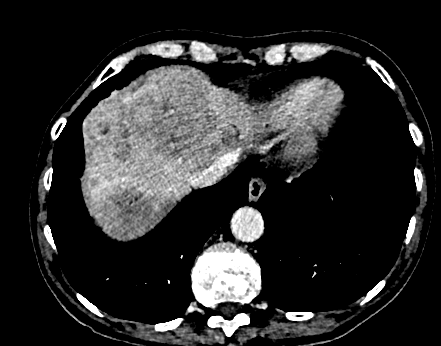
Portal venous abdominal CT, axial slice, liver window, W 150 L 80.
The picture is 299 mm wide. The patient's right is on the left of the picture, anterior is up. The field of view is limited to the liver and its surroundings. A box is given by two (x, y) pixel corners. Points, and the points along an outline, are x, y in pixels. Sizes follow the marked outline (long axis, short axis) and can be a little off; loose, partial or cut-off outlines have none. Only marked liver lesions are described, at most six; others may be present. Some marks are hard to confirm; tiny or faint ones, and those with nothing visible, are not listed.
{"findings": "This slice shows six marked areas, which belong to two liver lesions. (1a) Lobulated slightly hypoattenuating part in the liver, at (175, 135). It is larger on the slices below. (1b) Hypoattenuating part, in the right hepatic lobe, at (128, 202). It is larger on the slices below. (2) Hypoattenuating lesion in the left hepatic lobe, at (231, 138). (1c) Hypoattenuating part mostly in the right hepatic lobe, at (123, 150). It is larger on the slices below. (1d) Hypoattenuating part, in the right lobe, at (104, 129). It is larger on the slices below. (1e) Hypoattenuating part in the liver, at (166, 108). It is larger on the slices below.", "appearance": "Part 1a is hypoattenuating to the liver parenchyma by about 15 HU (80 versus 95 HU). It could be a cluster of lesions or two adjacent lesions that have merged.", "impression": "Multiple liver lesions in both lobes. All are hypoattenuating to the liver."}